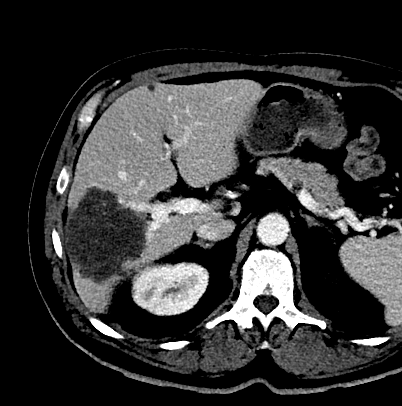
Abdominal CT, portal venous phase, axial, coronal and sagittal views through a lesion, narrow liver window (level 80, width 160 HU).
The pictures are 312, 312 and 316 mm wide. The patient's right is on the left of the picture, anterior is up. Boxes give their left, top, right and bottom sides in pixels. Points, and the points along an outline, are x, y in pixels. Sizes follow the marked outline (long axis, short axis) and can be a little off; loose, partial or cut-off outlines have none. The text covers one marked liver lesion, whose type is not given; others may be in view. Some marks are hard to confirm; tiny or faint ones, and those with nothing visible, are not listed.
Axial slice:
Rounded hypoattenuating mass in the right hepatic lobe, about 74 by 66 mm. Its attenuation is about 25 HU; the adjacent liver is about 90 HU. Its margin is well defined. It lies within left=62, top=187, right=146, bottom=282.
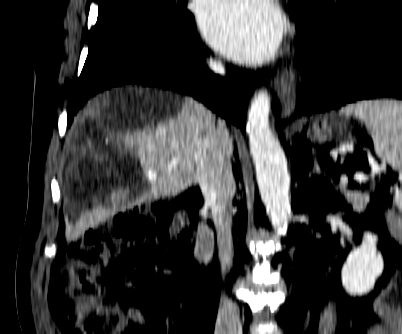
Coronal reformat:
Position: (99, 171).
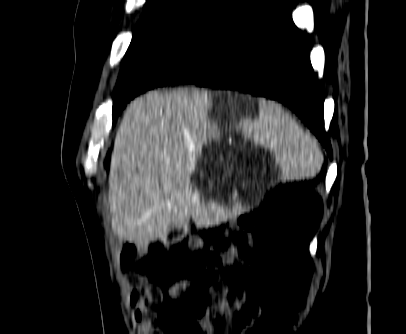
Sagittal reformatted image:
96 by 68 mm overall. Location on the image: left=191, top=90, right=279, bottom=208.
Impression: Rounded hypoattenuating mass in the right hepatic lobe.